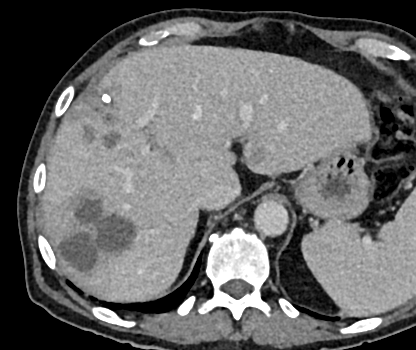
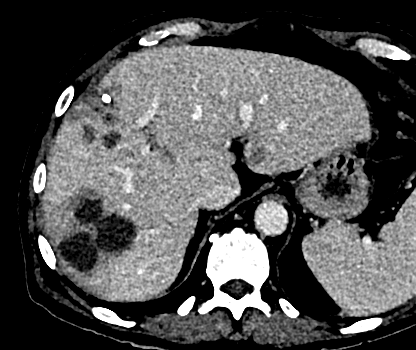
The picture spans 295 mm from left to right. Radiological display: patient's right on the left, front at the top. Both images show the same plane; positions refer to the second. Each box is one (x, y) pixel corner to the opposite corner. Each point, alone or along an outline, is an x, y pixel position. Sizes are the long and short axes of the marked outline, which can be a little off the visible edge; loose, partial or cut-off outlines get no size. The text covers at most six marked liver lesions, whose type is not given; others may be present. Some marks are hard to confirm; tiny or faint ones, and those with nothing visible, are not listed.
Portal venous CT of the liver, axial slice, soft-tissue window, then liver window.
- Findings: There are seven marked areas on this slice; they are parts of five liver lesions. (1) Lobulated hypoattenuating mass lesion, 58 x 48 mm overall, in the right lobe, toward the back, within (57, 190) to (135, 271). (2a) Hypoattenuating part, in the right hepatic lobe, toward the front, at (95, 108). (3) Oval hypoattenuating lesion, 16 x 12 mm, in the liver, within (247, 146) to (265, 165). (4) Hypoattenuating lesion, 14 x 11 mm, in the right lobe, within (102, 131) to (120, 148). (5) Hypoattenuating, poorly enhancing lesion, 13 x 11 mm, in the right hepatic lobe, within (81, 125) to (95, 142). (2b) Hypoattenuating part, in the right hepatic lobe, anteriorly, at (75, 115).
- Appearance: Lesion 1 measures about 30 HU against about 105 HU in the liver around it. It enhances only in part, measuring from about 10 to 75 HU. It may consist of adjoining lesions.
- Impression: Multiple liver lesions, up to 5.8 cm here. All are hypoattenuating to the liver.